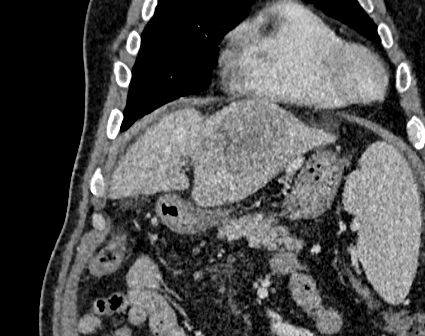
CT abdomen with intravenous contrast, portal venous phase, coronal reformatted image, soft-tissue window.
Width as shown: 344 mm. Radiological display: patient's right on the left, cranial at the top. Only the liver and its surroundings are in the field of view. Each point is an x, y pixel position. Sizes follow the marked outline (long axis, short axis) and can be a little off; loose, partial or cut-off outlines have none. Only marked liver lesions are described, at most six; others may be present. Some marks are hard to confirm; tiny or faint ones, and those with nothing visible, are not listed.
On this image: A rounded hypoattenuating mass is seen in the left lobe; it measures about 7.0 x 5.9 cm on this plane. It is hypoattenuating to the liver parenchyma by about 20 HU (75 versus 95 HU). It shows heterogeneous contrast enhancement, from about 40 to 110 HU.
Conclusion: Rounded hypoattenuating mass, 7.0 cm, in the left lobe.